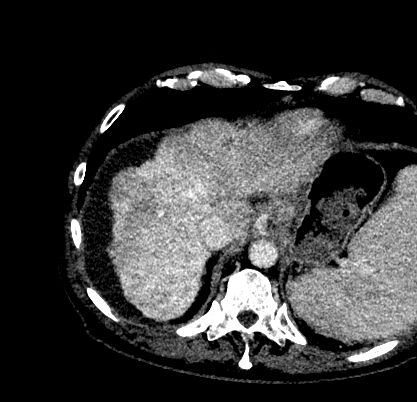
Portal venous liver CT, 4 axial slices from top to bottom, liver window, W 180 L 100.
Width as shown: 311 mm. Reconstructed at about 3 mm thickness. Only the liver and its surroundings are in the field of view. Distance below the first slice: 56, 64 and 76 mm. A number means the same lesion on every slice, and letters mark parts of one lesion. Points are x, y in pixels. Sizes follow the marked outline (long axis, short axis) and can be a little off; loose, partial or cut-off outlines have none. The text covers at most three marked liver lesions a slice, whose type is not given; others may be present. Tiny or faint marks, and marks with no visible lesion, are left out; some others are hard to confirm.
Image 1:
(1) A hypoattenuating lesion is seen in the left liver lobe; it measures about 8 x 5 mm on this slice. Position: (227, 143).
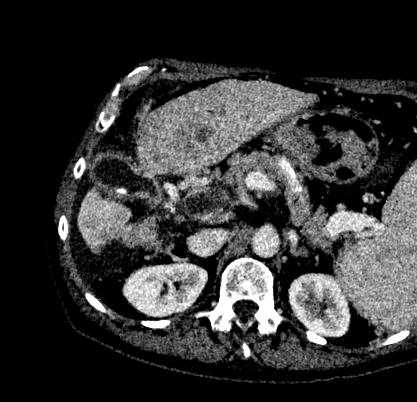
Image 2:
(2) Hypoattenuating focal lesion in the liver. It is hypoattenuating to the liver parenchyma by about 20 HU (90 versus 110 HU). Position: (188, 140).
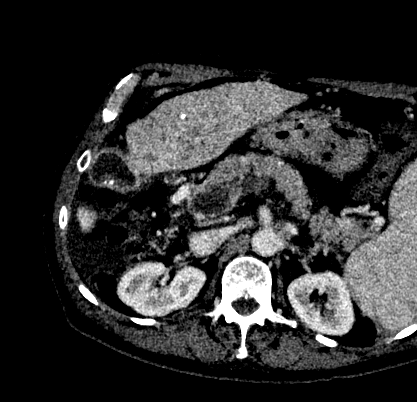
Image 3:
(2) Slightly hypoattenuating lesion in the liver. This slice passes near its lower end. It measures about 95 HU against about 110 HU in the liver around it. Position: (192, 134).
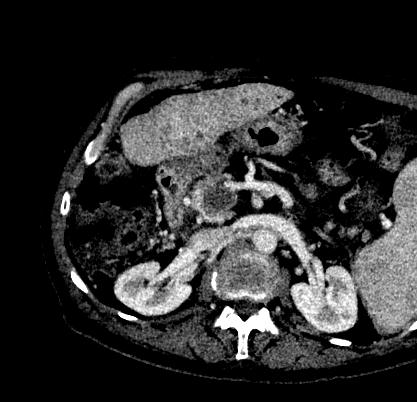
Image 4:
Two focal liver lesions are marked on this slice. (3) 5 mm hypoattenuating lesion in the left hepatic lobe, at (244, 101). (4) 4 mm hypoattenuating focal lesion in the liver, at (199, 135). At this size, both are too small to characterize.
IMPRESSION: Four marked liver lesions are seen on these slices.